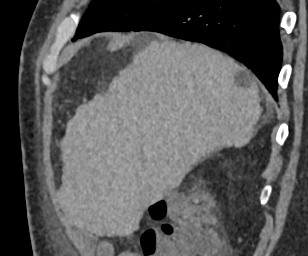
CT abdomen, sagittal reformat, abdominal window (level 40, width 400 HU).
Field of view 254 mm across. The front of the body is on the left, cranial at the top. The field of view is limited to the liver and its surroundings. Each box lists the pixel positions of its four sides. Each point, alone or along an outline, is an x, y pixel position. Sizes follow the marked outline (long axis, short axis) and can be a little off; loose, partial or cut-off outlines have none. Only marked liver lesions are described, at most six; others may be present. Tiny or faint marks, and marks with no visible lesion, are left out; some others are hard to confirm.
{"findings": "This plane shows a round hypoattenuating focal lesion in the right lobe, posteriorly, abutting the liver capsule, about 17 x 16 mm.", "appearance": "It is hypoattenuating to the liver parenchyma by about 65 HU (5 versus 70 HU). Its margin is well defined.", "position": "(238, 70) (246, 70) (252, 75) (253, 79) (248, 88) (241, 88) (240, 86) (237, 86) (235, 84) (234, 75).", "impression": "Round hypoattenuating focal lesion, 1.7 cm, in the right lobe."}